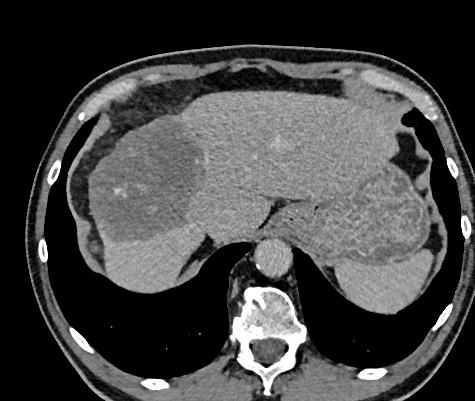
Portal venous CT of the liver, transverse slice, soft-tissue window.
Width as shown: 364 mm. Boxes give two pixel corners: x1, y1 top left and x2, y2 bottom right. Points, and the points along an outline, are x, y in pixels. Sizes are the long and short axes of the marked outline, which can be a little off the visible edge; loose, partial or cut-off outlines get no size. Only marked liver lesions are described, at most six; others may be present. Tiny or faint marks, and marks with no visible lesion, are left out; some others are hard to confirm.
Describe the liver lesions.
There is an oval poorly enhancing, hypoattenuating lesion mainly in the right lobe, abutting the liver capsule, measuring about 10.5 x 7.9 cm.
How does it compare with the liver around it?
It measures about 45 HU against about 90 HU in the liver around it.
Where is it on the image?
Location on the image: x1=90 y1=120 x2=203 y2=241.